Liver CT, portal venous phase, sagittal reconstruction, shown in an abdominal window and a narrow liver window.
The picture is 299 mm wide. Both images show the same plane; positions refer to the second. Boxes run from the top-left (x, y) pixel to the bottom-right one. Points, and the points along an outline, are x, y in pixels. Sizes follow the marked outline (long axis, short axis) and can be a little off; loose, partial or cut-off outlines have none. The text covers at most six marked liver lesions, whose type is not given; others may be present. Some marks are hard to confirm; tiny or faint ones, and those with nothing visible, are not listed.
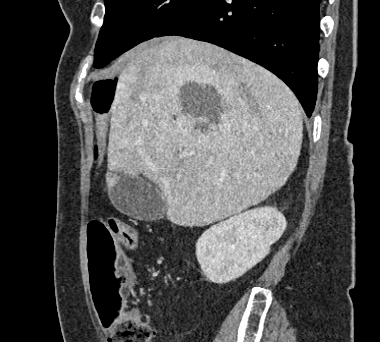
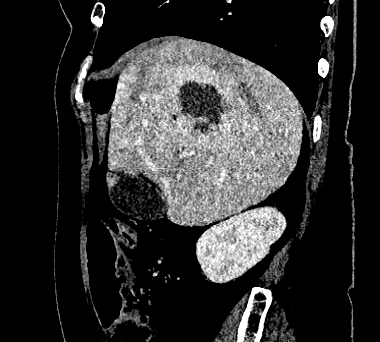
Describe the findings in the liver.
Large lobulated mass lesion with heterogeneous contrast enhancement in the right hepatic lobe.
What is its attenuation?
It is partially enhancing, ranging from about 20 to 145 HU. Its outline is notched, as when neighboring lesions touch.
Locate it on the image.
Position: (197, 97).